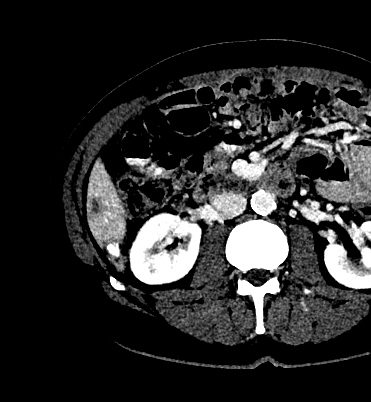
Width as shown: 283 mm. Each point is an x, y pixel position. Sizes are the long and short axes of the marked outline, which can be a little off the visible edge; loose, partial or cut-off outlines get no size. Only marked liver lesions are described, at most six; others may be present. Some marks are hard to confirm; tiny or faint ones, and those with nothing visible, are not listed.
Portal venous CT of the liver, transverse slice, liver window.
{"findings": "This slice shows two marked liver lesions. (1) Rounded hyperattenuating lesion, 1.2 x 1.1 cm, in the right lobe, at (113, 249). (2) 1.1 x 0.9 cm hypoattenuating lesion in the right liver lobe, at (95, 206).", "impression": "Multiple liver lesions in the right lobe, up to 1.2 cm here."}